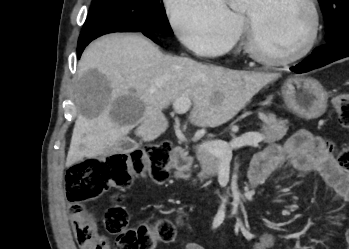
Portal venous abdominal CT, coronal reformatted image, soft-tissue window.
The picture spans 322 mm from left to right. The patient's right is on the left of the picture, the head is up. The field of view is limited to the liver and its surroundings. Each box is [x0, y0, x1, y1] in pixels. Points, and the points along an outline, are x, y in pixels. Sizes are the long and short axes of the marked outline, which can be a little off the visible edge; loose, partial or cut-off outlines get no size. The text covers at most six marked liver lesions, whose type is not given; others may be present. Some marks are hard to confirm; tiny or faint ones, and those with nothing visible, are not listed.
On this image: This plane shows three marked liver lesions. (1) Poorly enhancing, hypoattenuating mass, 71 x 44 mm overall, in the right hepatic lobe, outline 89,68 95,68 107,77 112,90 111,93 113,98 128,94 133,89 135,95 142,100 144,104 143,115 133,124 120,125 111,119 107,109 94,118 87,118 79,114 76,110 71,91 73,84 81,73. (2) Rounded hypoattenuating lesion, 15 x 13 mm, in the liver, outline 217,91 221,92 224,95 224,97 219,104 212,104 209,101 209,97 212,92. (3) Hypoattenuating lesion, 7 mm, in the right hepatic lobe, outline 79,144 84,144 85,147 83,149 79,149 78,147. Lesion 3 is too small to characterize. Lesion 1's attenuation is about 45 HU; the adjacent liver is about 105 HU. It may consist of adjoining lesions. It is well defined.
Impression: Multiple liver lesions, up to 7.1 cm here. All are hypoattenuating to the liver.